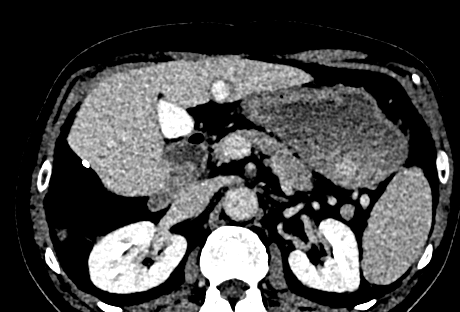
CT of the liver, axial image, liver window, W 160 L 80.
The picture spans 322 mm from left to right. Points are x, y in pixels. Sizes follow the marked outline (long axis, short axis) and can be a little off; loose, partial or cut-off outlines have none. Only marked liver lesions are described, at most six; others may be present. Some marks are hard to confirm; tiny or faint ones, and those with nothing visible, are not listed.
Description: Rounded hyperattenuating focal lesion in the left hepatic lobe, abutting the liver capsule, about 16 by 14 mm. It is hyperattenuating to the liver parenchyma by about 40 HU (140 versus 100 HU).
IMPRESSION: Rounded hyperattenuating focal lesion, 1.6 cm, in the left hepatic lobe.